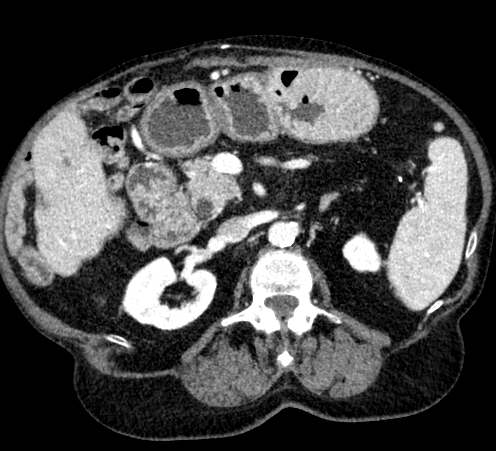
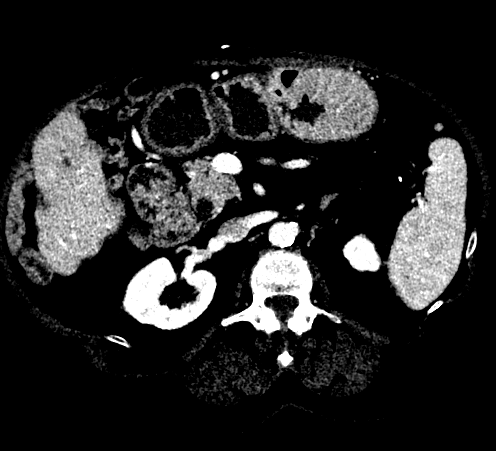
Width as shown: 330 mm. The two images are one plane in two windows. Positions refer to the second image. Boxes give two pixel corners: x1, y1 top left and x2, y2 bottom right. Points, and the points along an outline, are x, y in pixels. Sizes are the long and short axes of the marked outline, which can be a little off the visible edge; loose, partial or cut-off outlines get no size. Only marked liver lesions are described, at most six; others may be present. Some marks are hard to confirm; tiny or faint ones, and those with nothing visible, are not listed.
Portal venous abdominal CT, transverse slice, shown in an abdominal window and a narrow liver window.
A hypoattenuating focal lesion is seen in the right liver lobe; it measures about 5 mm on this slice. It is too small to characterize. Its bounding box is x1=63 y1=159 x2=69 y2=165.